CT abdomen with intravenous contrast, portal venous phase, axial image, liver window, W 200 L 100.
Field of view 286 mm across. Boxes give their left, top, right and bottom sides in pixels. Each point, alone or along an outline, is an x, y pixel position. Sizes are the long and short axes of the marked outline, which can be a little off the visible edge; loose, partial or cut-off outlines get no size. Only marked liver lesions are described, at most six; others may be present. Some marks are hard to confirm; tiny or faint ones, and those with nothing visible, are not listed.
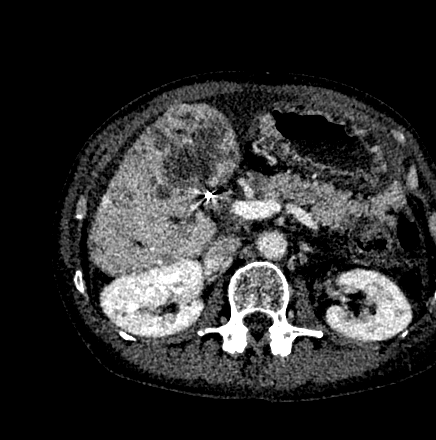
- Findings: There is a large lobulated hypoattenuating mass in the liver. This slice passes near its lower end.
- Appearance: It measures about 65 HU against about 110 HU in the liver around it. It is partially enhancing, ranging from about 30 to 110 HU. It could be a cluster of lesions or two adjacent lesions that have merged.
- Position: (195, 141).
- Impression: Large lobulated hypoattenuating mass in the liver on this slice.